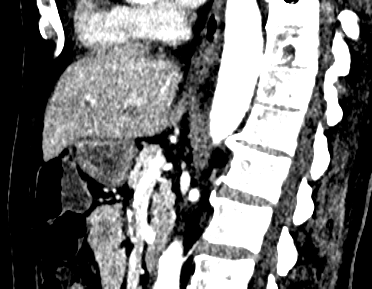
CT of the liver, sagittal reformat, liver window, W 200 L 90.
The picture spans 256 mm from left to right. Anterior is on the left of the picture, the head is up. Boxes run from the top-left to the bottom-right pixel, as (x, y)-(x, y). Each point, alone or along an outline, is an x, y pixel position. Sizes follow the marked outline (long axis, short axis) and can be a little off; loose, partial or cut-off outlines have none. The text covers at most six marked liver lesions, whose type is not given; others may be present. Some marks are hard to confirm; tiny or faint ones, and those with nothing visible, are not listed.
Description: Hypoattenuating lesion in the left lobe. It lies at (132, 111).
Conclusion: Hypoattenuating lesion in the left lobe on this plane.